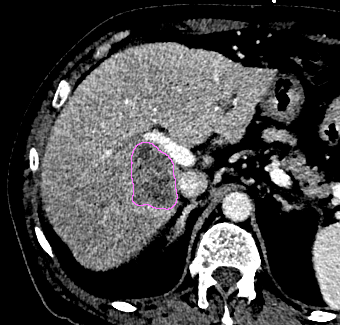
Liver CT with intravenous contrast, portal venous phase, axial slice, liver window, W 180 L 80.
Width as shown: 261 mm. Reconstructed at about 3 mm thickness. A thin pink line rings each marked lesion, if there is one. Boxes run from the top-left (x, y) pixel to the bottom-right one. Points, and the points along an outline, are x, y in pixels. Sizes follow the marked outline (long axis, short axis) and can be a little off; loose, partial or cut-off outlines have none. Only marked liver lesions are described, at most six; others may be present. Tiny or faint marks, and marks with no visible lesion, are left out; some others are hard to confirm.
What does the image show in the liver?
A hypoattenuating lesion is seen mostly in the right hepatic lobe; it measures about 54 by 35 mm on this slice.
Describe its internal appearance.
It is hypoattenuating to the liver parenchyma by about 30 HU (60 versus 90 HU).